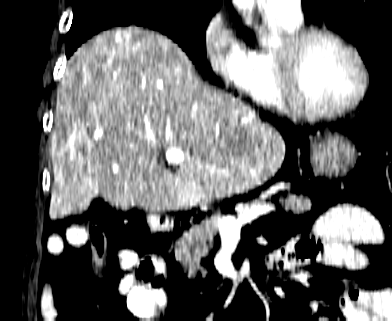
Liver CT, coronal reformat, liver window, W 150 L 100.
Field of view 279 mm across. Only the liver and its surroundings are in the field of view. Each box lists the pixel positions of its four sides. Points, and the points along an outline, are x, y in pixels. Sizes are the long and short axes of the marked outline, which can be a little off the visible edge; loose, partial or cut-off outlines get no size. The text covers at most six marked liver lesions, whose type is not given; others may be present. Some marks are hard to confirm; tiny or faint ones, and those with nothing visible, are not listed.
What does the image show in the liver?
Slightly hyperattenuating focal lesion in the right liver lobe.
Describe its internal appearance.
It measures about 145 HU against about 130 HU in the liver around it.
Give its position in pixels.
Position: (122, 36).